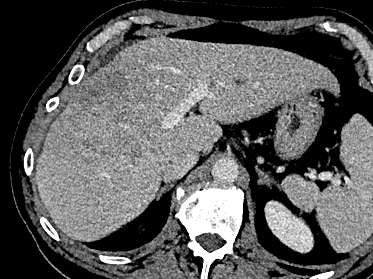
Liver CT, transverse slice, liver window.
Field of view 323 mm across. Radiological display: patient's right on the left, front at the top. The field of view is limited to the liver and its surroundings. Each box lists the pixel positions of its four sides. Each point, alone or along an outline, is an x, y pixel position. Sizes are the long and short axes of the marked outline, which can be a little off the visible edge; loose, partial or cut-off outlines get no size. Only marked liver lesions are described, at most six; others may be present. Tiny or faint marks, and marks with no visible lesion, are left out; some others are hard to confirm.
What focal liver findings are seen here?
At least two marked liver lesions are seen on this slice. (1) Faintly hypoattenuating lesion mostly in the right hepatic lobe, at (101, 87). (2) Hypoattenuating focal lesion in the left hepatic lobe, at (239, 82). It is larger on the slices below.
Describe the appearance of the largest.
Lesion 1 measures about 65 HU against about 75 HU in the liver around it.